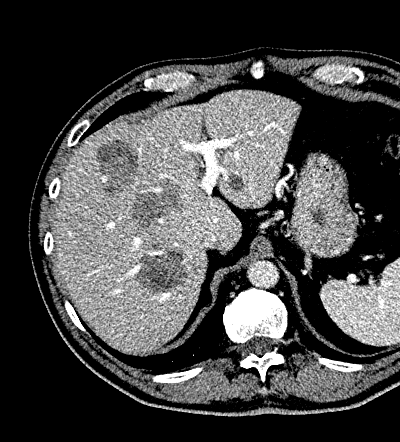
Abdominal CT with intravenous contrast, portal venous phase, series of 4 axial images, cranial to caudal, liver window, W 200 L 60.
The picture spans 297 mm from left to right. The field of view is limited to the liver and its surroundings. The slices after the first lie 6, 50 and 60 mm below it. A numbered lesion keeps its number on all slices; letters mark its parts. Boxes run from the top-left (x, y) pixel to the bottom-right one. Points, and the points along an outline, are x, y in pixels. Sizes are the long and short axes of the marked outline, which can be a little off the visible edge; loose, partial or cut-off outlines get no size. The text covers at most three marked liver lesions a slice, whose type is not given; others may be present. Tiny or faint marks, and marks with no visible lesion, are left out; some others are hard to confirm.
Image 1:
Four focal liver lesions are marked on this slice. (1) 41 by 31 mm oval poorly enhancing, hypoattenuating lesion in the right lobe, within (96, 140) to (138, 195). (2) Ovoid hypoattenuating, poorly enhancing mass lesion, 39 by 30 mm, in the right lobe, within (137, 249) to (186, 292). (3) Hypoattenuating, poorly enhancing lesion, 41 by 25 mm, mainly in the right lobe, within (131, 180) to (180, 225). Lesion 1's attenuation is about 50 HU; the adjacent liver is about 85 HU.
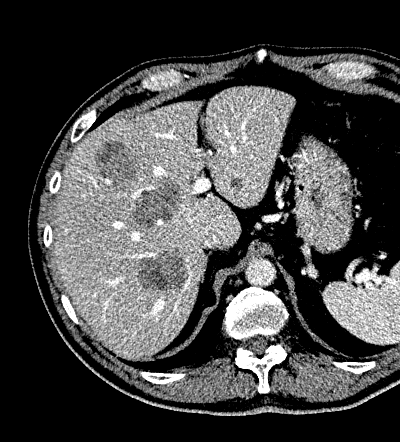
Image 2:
This slice shows four marked liver lesions. (3) 43 by 29 mm poorly enhancing, hypoattenuating mass mostly in the right hepatic lobe, within (132, 178) to (181, 228). (2) Round poorly enhancing, hypoattenuating lesion, 38 by 33 mm, in the right hepatic lobe, within (138, 249) to (187, 290). (1) 37 by 28 mm poorly enhancing, hypoattenuating lesion in the right hepatic lobe, toward the front, within (95, 142) to (137, 189). Lesion 3 measures about 55 HU against about 90 HU in the liver around it.
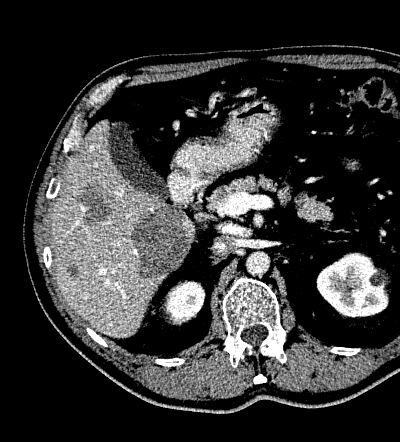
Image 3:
This slice shows three marked liver lesions. (4) Poorly enhancing, hypoattenuating mass, 55 by 43 mm, mostly in the right hepatic lobe, subcapsular, within (131, 207) to (190, 277). (5) 31 by 26 mm round hypoattenuating, poorly enhancing lesion in the right liver lobe, within (78, 183) to (112, 224). (6) Hypoattenuating focal lesion, 9 by 7 mm, in the right lobe, within (68, 266) to (78, 276). Lesion 4 measures about 50 HU against about 85 HU in the liver around it.
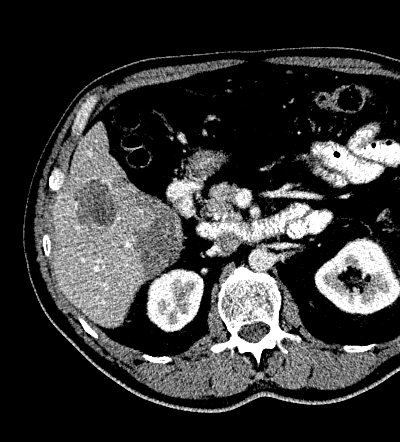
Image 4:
This slice shows two marked liver lesions. (4) 50 by 36 mm poorly enhancing, hypoattenuating lesion in the right hepatic lobe, subcapsular, within (135, 210) to (180, 275). (5) Poorly enhancing, hypoattenuating mass lesion, 37 by 33 mm, in the right liver lobe, within (74, 180) to (118, 227). Lesion 4 is hypoattenuating to the liver parenchyma by about 35 HU (45 versus 80 HU).
Conclusion: These slices show seven marked liver lesions in both lobes. The largest is 6.3 x 5.4 x 4.8 cm in extent (transverse x anteroposterior x craniocaudal), about 54 mL.